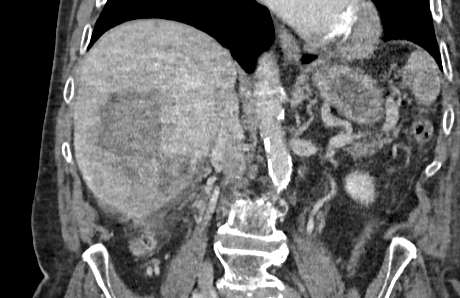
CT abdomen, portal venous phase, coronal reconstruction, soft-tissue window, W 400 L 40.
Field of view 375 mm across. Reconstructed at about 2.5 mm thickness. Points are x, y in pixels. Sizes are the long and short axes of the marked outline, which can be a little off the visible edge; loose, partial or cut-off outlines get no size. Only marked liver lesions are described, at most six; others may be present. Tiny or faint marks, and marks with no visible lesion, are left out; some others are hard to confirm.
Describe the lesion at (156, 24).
Hypoattenuating focal lesion in the right hepatic lobe, about 4 mm. It is too small to characterize.
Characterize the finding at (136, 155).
Large hypoattenuating mass in the right lobe. It is hypoattenuating to the liver parenchyma by about 40 HU (65 versus 105 HU). It enhances only in part, measuring from about 30 to 110 HU.